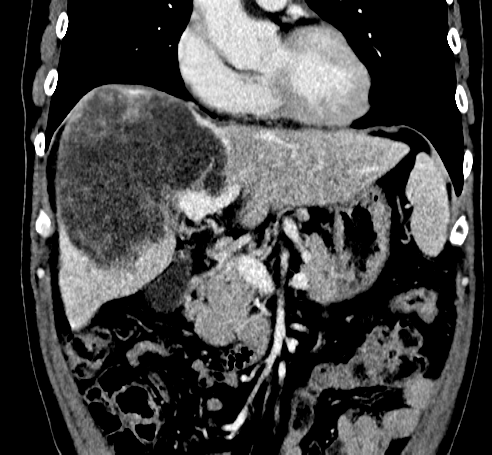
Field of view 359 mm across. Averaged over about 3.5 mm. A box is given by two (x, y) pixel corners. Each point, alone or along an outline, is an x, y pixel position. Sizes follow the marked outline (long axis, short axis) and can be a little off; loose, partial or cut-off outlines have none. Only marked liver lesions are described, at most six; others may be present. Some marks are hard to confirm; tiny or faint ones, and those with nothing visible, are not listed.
Portal venous liver CT, coronal reconstruction, liver window.
There is a poorly enhancing, hypoattenuating lesion mostly in the right hepatic lobe, abutting the liver capsule, measuring about 138 by 120 mm. Its attenuation is about 35 HU; the adjacent liver is about 95 HU. Its bounding box is (58, 86)-(225, 270).